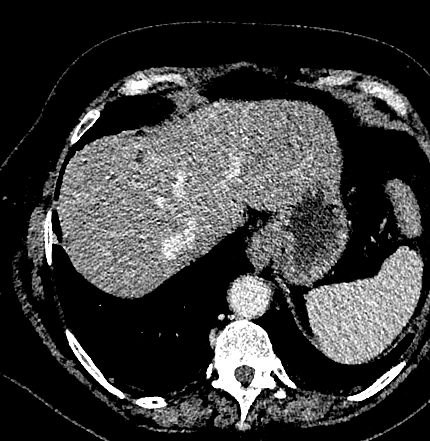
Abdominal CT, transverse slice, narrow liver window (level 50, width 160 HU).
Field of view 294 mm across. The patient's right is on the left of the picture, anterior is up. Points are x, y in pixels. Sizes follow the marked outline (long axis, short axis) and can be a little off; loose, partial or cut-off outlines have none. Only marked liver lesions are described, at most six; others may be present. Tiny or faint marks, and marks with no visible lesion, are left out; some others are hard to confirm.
On this image: A hypoattenuating lesion is seen in the liver; it measures about 0.8 x 0.6 cm on this slice. At this size it is too small to characterize. It lies at (140, 155).
Summary: Hypoattenuating lesion in the liver, 8 mm on this slice.